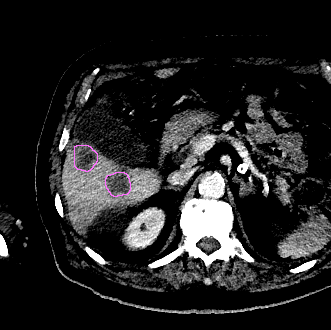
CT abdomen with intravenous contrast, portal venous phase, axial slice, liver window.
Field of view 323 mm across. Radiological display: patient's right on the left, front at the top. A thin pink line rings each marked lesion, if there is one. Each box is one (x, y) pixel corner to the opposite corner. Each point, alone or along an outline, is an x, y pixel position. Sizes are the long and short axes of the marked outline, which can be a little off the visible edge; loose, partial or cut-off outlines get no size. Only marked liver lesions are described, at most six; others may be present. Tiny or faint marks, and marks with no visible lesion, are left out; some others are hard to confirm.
{"findings": "Two marked liver lesions are seen on this slice. (1) Round poorly enhancing, hypoattenuating focal lesion, 26 x 23 mm, in the right hepatic lobe, at (85, 158). (2) Round hypoattenuating, poorly enhancing focal lesion, 25 x 24 mm, in the right hepatic lobe, at (118, 184).", "appearance": "Lesion 1 measures about 35 HU against about 80 HU in the liver around it.", "impression": "Multiple liver lesions in the right lobe, up to 2.6 cm here."}